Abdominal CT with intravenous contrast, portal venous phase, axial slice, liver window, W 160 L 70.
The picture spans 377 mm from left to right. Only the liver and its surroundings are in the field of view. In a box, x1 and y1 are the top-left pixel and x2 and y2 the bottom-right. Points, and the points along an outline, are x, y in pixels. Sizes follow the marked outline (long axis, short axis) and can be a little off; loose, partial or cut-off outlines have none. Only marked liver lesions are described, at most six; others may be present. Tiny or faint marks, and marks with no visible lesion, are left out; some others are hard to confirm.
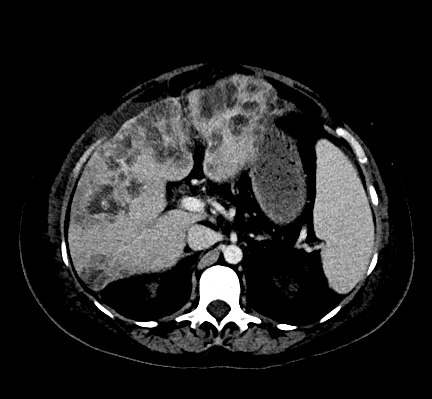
This slice shows at least five marked areas, which belong to at least two liver lesions. (1a) Large hypoattenuating part, in the liver, at (166, 130). (1b) Large lobulated hypoattenuating part, in the left lobe, at (243, 103). (1c) 42 x 30 mm hypoattenuating part in the right liver lobe, posteriorly, within x1=80 y1=255 x2=127 y2=289. (1d) 16 x 11 mm ovoid hypoattenuating, poorly enhancing part in the left hepatic lobe, within x1=209 y1=132 x2=221 y2=149. (2) 9 x 7 mm hypoattenuating focal lesion in the left hepatic lobe, within x1=206 y1=163 x2=214 y2=171. Part 1a's attenuation is about 55 HU; the adjacent liver is about 80 HU. It may consist of adjoining lesions.